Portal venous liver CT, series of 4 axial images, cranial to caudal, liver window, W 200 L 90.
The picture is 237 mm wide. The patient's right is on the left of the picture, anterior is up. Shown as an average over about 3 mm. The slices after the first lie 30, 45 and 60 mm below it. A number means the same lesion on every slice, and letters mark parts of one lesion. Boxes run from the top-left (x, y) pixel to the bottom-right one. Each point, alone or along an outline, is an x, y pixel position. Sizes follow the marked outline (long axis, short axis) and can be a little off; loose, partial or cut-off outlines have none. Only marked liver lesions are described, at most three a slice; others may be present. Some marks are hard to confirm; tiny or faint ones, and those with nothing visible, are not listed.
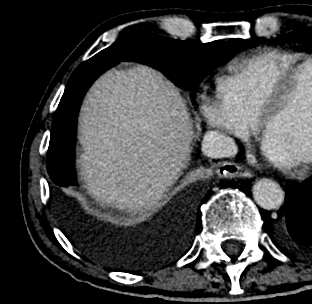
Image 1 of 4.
No liver lesion is outlined on this slice. The liver measures about 105 HU.
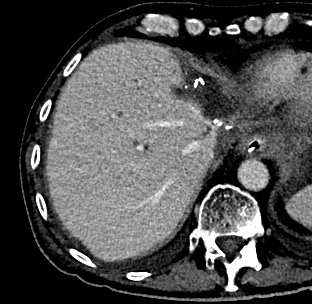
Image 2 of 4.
No liver lesion is outlined on this slice. Liver attenuation is about 105 HU.
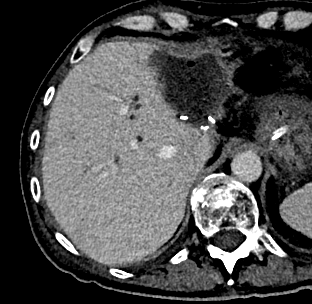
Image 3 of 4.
No marked lesion here. The liver measures about 105 HU.
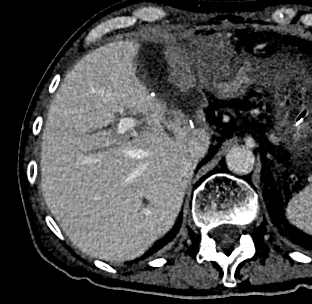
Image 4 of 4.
No liver lesion is outlined on this slice. Liver attenuation is about 105 HU.
IMPRESSION: No focal liver lesion is marked in this scan.